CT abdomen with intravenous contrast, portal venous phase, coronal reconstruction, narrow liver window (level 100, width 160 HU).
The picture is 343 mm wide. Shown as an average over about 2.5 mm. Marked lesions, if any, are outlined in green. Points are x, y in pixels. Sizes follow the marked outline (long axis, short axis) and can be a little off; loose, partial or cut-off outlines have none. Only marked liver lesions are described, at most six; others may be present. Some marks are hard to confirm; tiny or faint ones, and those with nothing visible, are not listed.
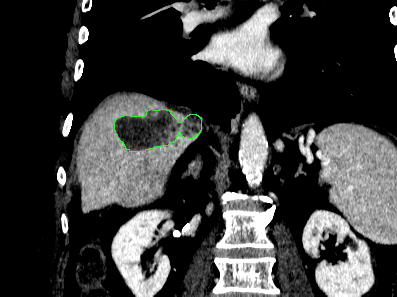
Findings: There is a lobulated poorly enhancing, hypoattenuating lesion in the right hepatic lobe, measuring about 7.4 x 3.2 cm overall. Its attenuation is about 50 HU; the adjacent liver is about 115 HU. It could be a cluster of lesions or two adjacent lesions that have merged.
Summary: Lobulated poorly enhancing, hypoattenuating lesion, 7.4 cm, in the right hepatic lobe.